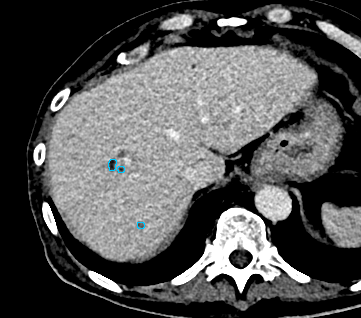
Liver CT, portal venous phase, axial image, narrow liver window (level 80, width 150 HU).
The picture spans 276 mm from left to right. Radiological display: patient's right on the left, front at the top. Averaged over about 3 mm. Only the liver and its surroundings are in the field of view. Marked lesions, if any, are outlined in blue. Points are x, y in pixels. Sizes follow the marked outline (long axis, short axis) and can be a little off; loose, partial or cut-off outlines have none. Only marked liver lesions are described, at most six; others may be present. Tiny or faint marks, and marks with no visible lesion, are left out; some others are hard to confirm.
This slice shows three marked liver lesions. (1) 8 by 5 mm hypoattenuating lesion in the right liver lobe, at (112, 163). (2) Hypoattenuating focal lesion, 5 mm, in the right hepatic lobe, toward the back, at (140, 225). (3) 5 mm hypoattenuating lesion in the right lobe, at (121, 169). At this size, all are too small to characterize.